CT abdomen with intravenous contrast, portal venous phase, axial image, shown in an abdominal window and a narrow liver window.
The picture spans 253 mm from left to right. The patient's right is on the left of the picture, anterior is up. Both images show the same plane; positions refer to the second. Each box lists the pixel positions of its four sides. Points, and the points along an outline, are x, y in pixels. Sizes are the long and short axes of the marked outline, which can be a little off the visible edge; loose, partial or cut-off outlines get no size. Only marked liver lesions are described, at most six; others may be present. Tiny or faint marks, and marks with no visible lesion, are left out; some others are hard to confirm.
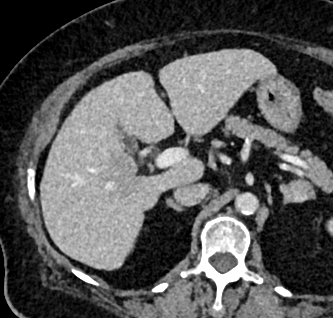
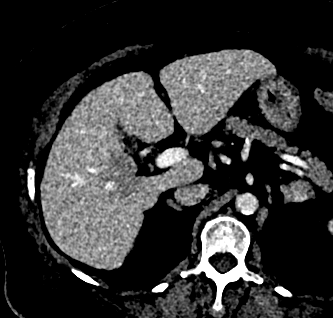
Description: An oval hypoattenuating lesion is seen in the right lobe; it measures about 34 by 23 mm on this slice. It is hypoattenuating to the liver parenchyma by about 25 HU (85 versus 110 HU). Its bounding box is left=106, top=153, right=136, bottom=194.
Summary: Oval hypoattenuating lesion in the right lobe, 3.4 cm on this slice.